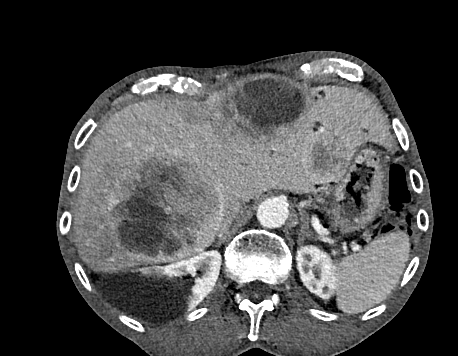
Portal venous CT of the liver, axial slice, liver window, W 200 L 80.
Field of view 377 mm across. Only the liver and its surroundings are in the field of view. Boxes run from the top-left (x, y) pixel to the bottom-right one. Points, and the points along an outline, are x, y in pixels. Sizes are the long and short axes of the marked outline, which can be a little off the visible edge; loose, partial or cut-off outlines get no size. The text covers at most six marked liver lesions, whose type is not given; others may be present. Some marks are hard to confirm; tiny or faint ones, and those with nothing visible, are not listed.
On this image: Three marked liver lesions are seen on this slice. (1) Rounded hypoattenuating mass lesion, 94 by 83 mm, mostly in the right hepatic lobe, within (108, 159) to (220, 258). (2) Large hypoattenuating, poorly enhancing lesion in the left liver lobe, at (263, 104). It is larger on the slices below. (3) 34 by 29 mm rounded hypoattenuating lesion in the left lobe, within (311, 137) to (347, 174). Lesion 1 measures about 60 HU against about 90 HU in the liver around it. It is partially enhancing, ranging from about 25 to 100 HU.
IMPRESSION: Three liver lesions in both lobes on this slice. All are hypoattenuating to the liver.